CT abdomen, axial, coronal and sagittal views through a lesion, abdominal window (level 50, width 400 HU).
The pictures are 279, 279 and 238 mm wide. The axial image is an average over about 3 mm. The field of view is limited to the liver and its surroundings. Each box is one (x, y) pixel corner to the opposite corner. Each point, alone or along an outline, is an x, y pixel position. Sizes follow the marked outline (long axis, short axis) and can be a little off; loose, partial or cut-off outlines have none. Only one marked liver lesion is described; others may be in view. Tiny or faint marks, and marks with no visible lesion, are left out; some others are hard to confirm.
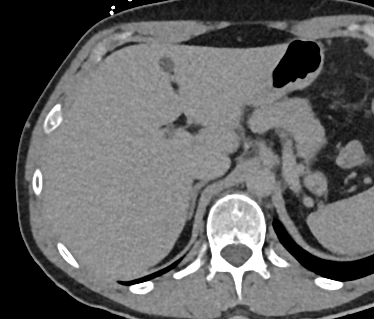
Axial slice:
A round hypoattenuating focal lesion is seen in the liver; it measures about 12 by 10 mm on this slice. It measures about 10 HU against about 75 HU in the liver around it. It is well circumscribed. Its edge follows 162,57 168,57 171,59 173,63 172,68 166,71 161,68 159,65 159,60.
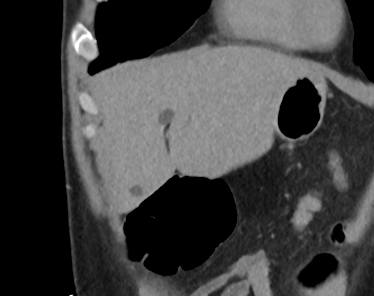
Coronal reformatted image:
14 by 10 mm. Outline: 165,109 170,109 173,113 173,116 171,120 166,124 160,124 159,114.
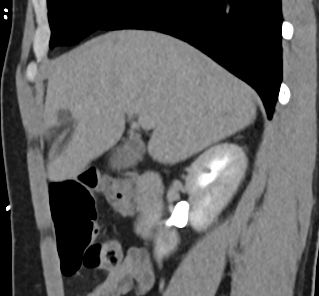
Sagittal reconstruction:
13 by 12 mm. Its outline runs through 59,109 67,109 70,111 71,116 69,120 64,124 60,124 57,121 57,111.
Conclusion: The lesion has a longest axial diameter of 12 mm over all slices, spans 12 mm from top to bottom and holds about 0.81 mL.